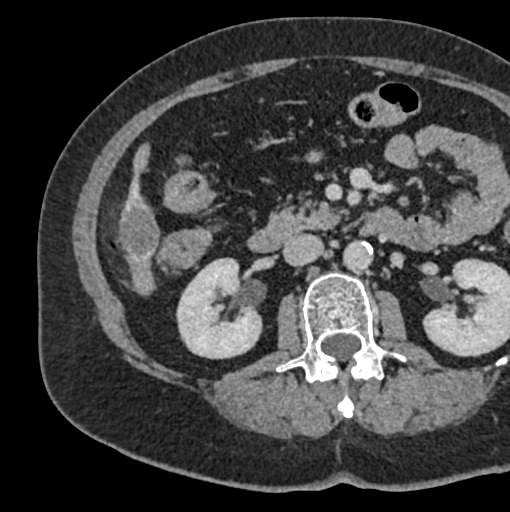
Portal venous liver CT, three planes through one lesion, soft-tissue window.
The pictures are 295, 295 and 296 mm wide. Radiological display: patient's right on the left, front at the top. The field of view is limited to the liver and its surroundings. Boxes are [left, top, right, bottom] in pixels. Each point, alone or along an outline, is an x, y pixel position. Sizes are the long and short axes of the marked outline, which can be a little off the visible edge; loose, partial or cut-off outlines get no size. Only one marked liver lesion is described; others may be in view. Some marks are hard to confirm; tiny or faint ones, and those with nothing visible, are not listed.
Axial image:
A rounded focal lesion is seen in the right liver lobe; it measures about 2.5 x 2.2 cm on this slice. Its edge follows 134,212 147,214 152,219 157,231 154,245 143,254 137,254 128,249 121,238 122,222 127,215.
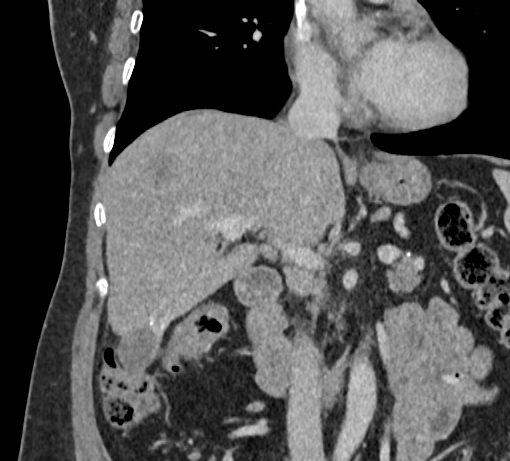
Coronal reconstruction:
2.4 x 2.1 cm. Outline: 142,327 150,328 156,335 156,352 147,364 136,367 133,362 126,362 125,359 121,357 119,351 122,340 126,335 135,328.
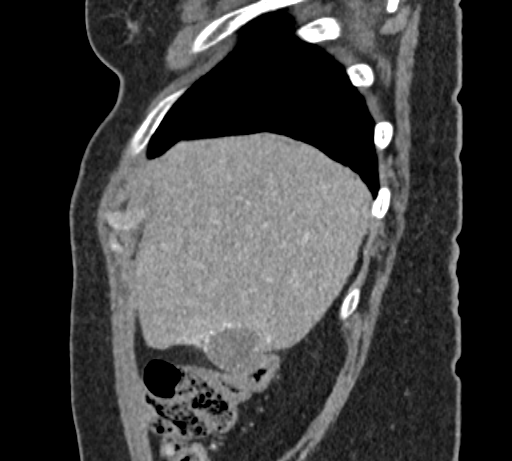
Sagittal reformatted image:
2.8 x 2.6 cm. Its outline runs through 227,328 251,328 254,330 255,343 252,349 252,360 251,364 247,367 228,367 227,365 221,364 215,357 212,340 215,335.
Impression: The lesion has a longest axial diameter of 26 mm over all slices, spans 24 mm from top to bottom and holds about 6.9 mL.